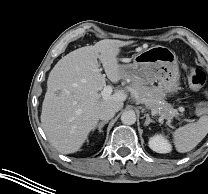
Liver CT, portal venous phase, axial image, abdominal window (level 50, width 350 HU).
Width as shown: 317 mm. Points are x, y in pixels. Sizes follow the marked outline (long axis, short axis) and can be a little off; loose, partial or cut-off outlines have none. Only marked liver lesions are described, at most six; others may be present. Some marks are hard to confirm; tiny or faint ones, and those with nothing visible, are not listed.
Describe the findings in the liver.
A hypoattenuating, poorly enhancing lesion is seen in the right lobe; it measures about 12 by 11 mm on this slice.
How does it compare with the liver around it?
It measures about 60 HU against about 95 HU in the liver around it.
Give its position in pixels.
It lies at (57, 93).